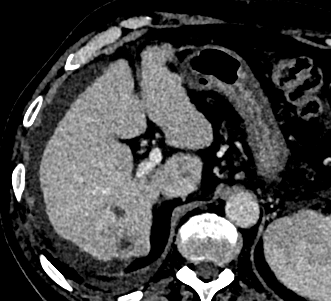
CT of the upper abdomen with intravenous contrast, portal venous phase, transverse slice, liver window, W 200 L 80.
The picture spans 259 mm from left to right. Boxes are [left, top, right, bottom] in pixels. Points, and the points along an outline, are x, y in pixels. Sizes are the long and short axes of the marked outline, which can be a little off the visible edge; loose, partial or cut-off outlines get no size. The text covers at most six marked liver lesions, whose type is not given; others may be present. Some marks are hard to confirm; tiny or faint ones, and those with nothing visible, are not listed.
Two focal liver lesions are marked on this slice. (1) Hypoattenuating, poorly enhancing focal lesion, in the right hepatic lobe, toward the back, at (121, 243). (2) 10 x 7 mm oval hypoattenuating lesion in the right lobe, posteriorly, within [113, 207, 124, 216]. Lesion 1's attenuation is about 50 HU; the adjacent liver is about 90 HU.